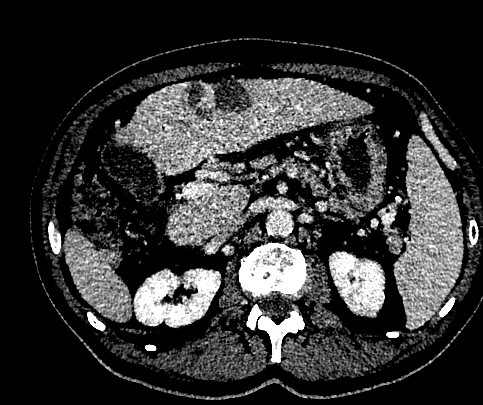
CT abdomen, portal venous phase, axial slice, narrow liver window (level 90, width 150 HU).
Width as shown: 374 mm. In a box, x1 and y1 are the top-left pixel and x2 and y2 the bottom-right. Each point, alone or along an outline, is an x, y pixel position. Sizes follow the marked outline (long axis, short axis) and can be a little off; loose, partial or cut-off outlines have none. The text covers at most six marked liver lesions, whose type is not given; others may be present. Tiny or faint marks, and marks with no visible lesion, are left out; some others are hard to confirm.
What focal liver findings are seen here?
This slice shows two marked areas that join into one lesion outside it. (1a) Round hypoattenuating part mainly in the left lobe, abutting the liver capsule, at (230, 95). It is larger on the slices above. (1b) Lobulated hypoattenuating part in the liver, at (194, 95). It is larger on the slices above.
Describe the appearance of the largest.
Part 1a's attenuation is about 40 HU; the adjacent liver is about 100 HU. Its margin is well defined.